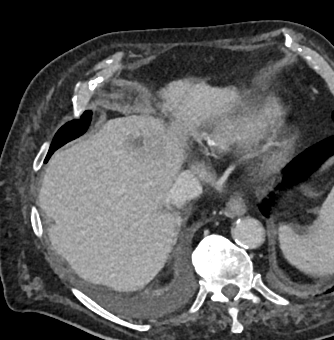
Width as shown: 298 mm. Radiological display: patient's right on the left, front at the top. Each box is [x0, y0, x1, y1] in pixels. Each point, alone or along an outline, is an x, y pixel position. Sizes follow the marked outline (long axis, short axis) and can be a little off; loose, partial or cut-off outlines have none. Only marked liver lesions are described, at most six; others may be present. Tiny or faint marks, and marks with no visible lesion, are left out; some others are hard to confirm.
Liver CT, portal venous phase, transverse slice, soft-tissue window, W 400 L 50.
There is an ovoid hypoattenuating mass in the liver. This slice passes near its upper end. It measures about 75 HU against about 95 HU in the liver around it. It enhances only in part, measuring from about 30 to 95 HU. It lies at (155, 146).